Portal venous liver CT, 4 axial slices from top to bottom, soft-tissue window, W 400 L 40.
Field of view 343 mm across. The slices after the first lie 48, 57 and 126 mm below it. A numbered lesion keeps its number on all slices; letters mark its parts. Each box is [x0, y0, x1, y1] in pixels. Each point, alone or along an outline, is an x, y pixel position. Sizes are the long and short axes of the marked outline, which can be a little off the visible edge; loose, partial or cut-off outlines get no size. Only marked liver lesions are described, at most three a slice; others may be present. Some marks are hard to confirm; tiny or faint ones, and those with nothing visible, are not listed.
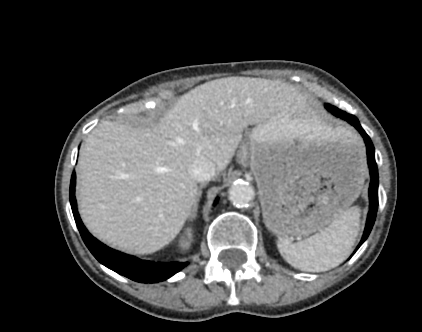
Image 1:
No liver lesion is outlined on this slice.
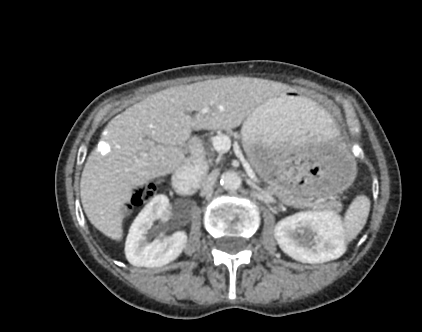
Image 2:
(1) This slice shows a rounded markedly hyperattenuating lesion in the right liver lobe, about 1.1 x 1.0 cm. A markedly hyperattenuating focus of over 500 HU lies within it at (103, 147). Its bounding box is [98, 142, 110, 154].
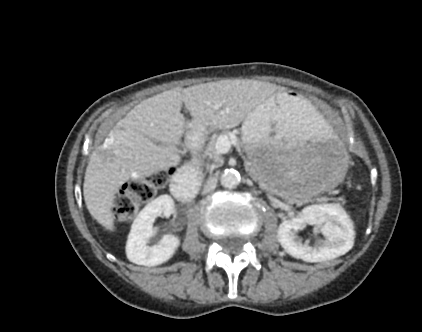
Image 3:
(1) An ovoid hypoattenuating lesion is seen in the right hepatic lobe; it measures about 1.2 x 0.9 cm on this slice. It is hypoattenuating to the liver parenchyma by about 30 HU (85 versus 115 HU). It lies within [101, 148, 113, 160].
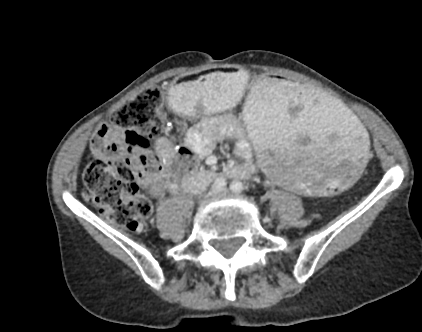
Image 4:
No marked lesion here.
Summary: One liver lesion is marked in the scan in the right lobe. It is 1.3 x 1.6 x 2.1 cm in extent (transverse x anteroposterior x craniocaudal), about 1.5 mL.